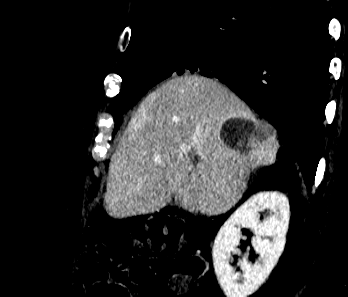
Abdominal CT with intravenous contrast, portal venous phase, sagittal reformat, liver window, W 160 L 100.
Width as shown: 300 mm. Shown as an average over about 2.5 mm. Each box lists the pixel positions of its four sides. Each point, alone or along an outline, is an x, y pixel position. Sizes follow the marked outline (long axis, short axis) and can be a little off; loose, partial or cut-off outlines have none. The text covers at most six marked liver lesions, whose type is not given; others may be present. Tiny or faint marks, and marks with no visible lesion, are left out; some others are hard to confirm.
- Findings: Hypoattenuating lesion in the right liver lobe, posteriorly.
- Appearance: Its attenuation is about 50 HU; the adjacent liver is about 110 HU. It is partially enhancing, ranging from about 35 to 90 HU.
- Position: (243, 135).
- Impression: Hypoattenuating lesion in the right liver lobe on this plane.